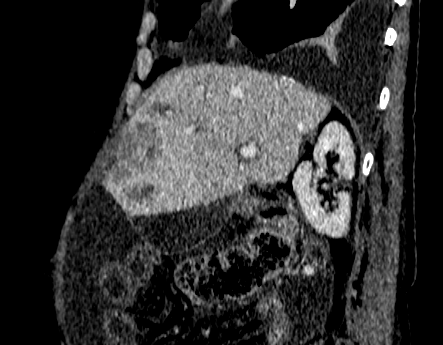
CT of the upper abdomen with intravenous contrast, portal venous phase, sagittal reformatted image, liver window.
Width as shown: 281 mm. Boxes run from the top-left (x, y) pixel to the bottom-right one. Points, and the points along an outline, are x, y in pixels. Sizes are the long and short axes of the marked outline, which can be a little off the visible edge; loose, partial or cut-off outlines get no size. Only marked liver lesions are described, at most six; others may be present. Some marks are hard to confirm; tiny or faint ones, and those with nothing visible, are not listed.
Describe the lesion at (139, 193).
Oval hypoattenuating lesion in the liver, about 1.8 x 1.2 cm. Its attenuation is about 65 HU; the adjacent liver is about 110 HU.
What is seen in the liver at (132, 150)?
Hypoattenuating lesion in the liver, about 4.1 x 3.1 cm. It is hypoattenuating to the liver parenchyma by about 25 HU (80 versus 105 HU).